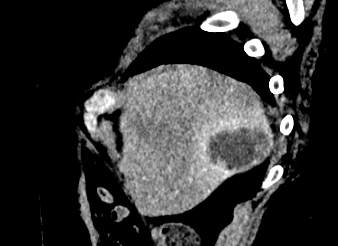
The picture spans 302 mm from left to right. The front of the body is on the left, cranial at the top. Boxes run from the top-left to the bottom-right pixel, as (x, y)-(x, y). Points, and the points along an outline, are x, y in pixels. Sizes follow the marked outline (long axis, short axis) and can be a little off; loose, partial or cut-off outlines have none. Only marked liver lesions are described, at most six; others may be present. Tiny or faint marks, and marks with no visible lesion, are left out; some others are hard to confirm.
CT abdomen, sagittal reformat, liver window, W 180 L 50.
On this image: An oval hypoattenuating mass is seen in the right hepatic lobe, toward the back; it measures about 55 x 38 mm on this plane. It is hypoattenuating to the liver parenchyma by about 60 HU (25 versus 85 HU). Its edge follows (241, 129) (249, 130) (257, 129) (266, 135) (267, 145) (263, 156) (259, 160) (252, 163) (250, 166) (237, 170) (228, 169) (223, 164) (214, 162) (210, 158) (209, 154) (209, 144) (212, 138) (216, 134) (223, 131) (234, 132) (239, 131).
Impression: Oval hypoattenuating mass, 5.5 cm, in the right hepatic lobe.